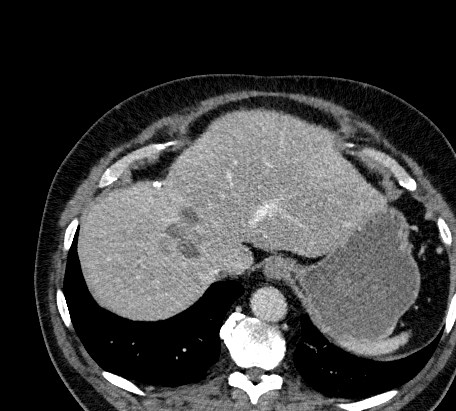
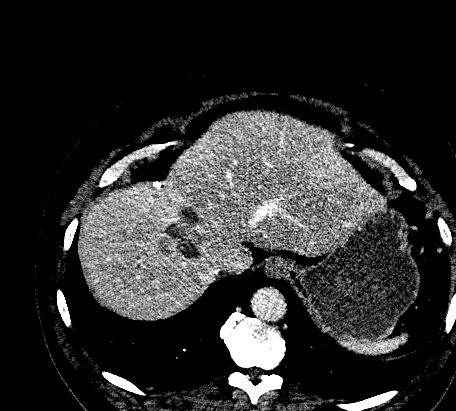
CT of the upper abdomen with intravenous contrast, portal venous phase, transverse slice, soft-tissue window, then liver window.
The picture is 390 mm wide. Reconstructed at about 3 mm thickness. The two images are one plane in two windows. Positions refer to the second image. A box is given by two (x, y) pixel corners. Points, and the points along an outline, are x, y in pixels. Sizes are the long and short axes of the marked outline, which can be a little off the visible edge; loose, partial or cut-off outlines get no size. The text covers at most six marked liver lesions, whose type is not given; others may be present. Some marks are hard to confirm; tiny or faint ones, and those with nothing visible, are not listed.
One marked liver lesion appears as two separate parts on this slice. (1a) Hypoattenuating part, 44 x 26 mm, in the liver, outline (185, 208) (190, 208) (193, 210) (198, 218) (198, 221) (192, 227) (192, 229) (199, 236) (199, 242) (197, 245) (199, 255) (193, 258) (189, 258) (181, 254) (177, 250) (175, 243) (169, 238) (166, 233) (166, 228) (170, 224) (177, 223) (179, 221) (179, 213) (181, 210). (1b) Hypoattenuating, poorly enhancing part, 14 x 8 mm, in the right hepatic lobe, outline (164, 239) (167, 241) (167, 247) (169, 250) (169, 253) (167, 254) (163, 253) (160, 250) (159, 246) (159, 242). Part 1a is hypoattenuating to the liver parenchyma by about 50 HU (45 versus 95 HU). It enhances only in part, measuring from about 10 to 85 HU.